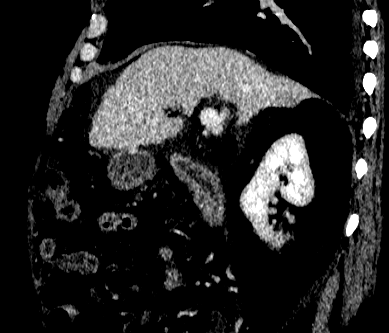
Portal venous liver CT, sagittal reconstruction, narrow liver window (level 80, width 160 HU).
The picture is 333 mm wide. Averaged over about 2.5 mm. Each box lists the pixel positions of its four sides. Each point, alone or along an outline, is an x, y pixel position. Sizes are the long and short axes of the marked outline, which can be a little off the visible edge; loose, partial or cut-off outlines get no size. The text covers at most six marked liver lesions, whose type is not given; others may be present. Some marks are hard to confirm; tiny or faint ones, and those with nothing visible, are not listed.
Description: A mildly hypoattenuating focal lesion is seen in the liver. This plane passes near its edge. It is hypoattenuating to the liver parenchyma by about 15 HU (85 versus 100 HU). Location on the image: (287, 99).
IMPRESSION: Mildly hypoattenuating focal lesion in the liver on this plane.